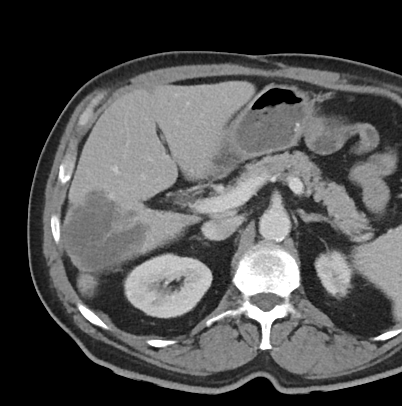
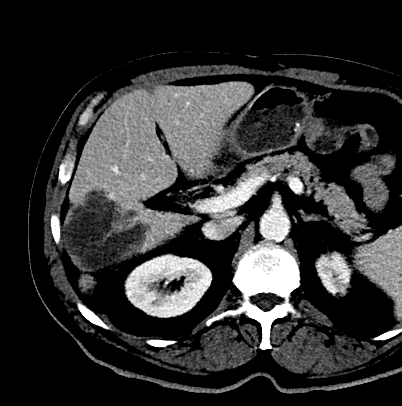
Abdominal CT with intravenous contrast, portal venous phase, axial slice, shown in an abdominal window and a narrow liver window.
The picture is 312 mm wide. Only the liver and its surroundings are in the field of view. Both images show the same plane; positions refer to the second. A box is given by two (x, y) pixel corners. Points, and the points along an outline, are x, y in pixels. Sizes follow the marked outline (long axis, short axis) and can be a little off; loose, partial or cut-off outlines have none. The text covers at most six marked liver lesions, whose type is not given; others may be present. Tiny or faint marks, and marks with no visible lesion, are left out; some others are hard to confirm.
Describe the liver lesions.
There is a round hypoattenuating lesion in the right liver lobe, subcapsular, measuring about 68 x 62 mm.
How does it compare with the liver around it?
Its attenuation is about 30 HU; the adjacent liver is about 90 HU.
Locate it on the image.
Position: (62, 190)-(148, 272).